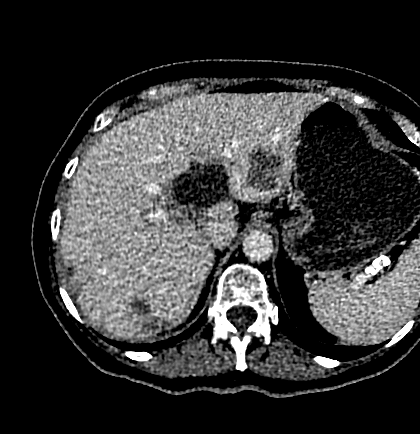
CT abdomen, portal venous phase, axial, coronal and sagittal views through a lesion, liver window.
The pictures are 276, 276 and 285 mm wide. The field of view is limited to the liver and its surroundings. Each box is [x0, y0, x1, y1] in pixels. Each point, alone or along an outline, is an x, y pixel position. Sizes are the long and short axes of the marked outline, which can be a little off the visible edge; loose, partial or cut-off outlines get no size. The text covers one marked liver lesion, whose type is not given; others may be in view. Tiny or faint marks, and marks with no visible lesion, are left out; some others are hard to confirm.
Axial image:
A round hypoattenuating, poorly enhancing focal lesion is seen mostly in the left hepatic lobe; it measures about 2.9 x 2.5 cm on this slice. Its attenuation is about 55 HU; the adjacent liver is about 105 HU. Outline: 257,148 270,150 281,156 283,159 280,179 277,185 269,190 261,190 247,182 249,155.
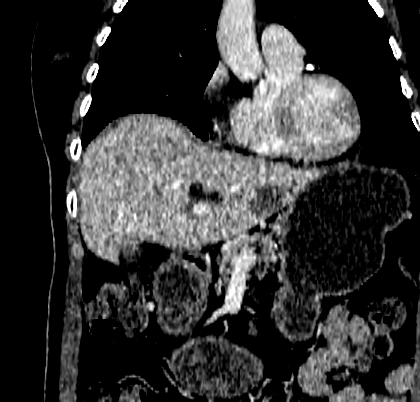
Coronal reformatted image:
2.5 x 2.1 cm. Its edge follows 268,183 270,183 271,186 278,186 279,189 282,189 284,197 280,209 278,209 277,212 272,212 271,215 254,215 254,213 249,209 249,198 257,186 267,186.
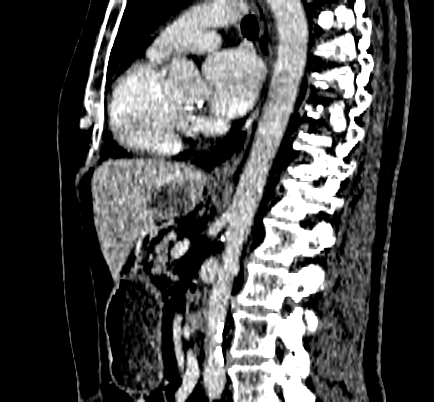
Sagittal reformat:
2.8 x 2.2 cm. Outline: 168,183 183,183 184,186 187,186 190,206 186,212 181,212 180,215 160,215 159,212 155,212 155,210 151,209 149,206 149,195 152,189 156,189 157,186 167,186.
Conclusion: The lesion is 2.5 x 2.8 x 2.2 cm in extent (transverse x anteroposterior x craniocaudal), about 8.3 mL.